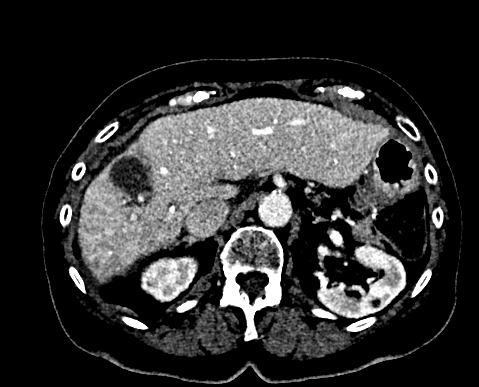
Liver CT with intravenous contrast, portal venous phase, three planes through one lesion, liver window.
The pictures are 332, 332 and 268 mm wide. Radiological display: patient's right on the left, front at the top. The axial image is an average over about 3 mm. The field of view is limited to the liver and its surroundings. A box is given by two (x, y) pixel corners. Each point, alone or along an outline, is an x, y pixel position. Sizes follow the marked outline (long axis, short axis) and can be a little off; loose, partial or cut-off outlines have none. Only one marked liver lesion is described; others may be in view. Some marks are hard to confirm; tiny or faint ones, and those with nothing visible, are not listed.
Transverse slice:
This slice shows a poorly enhancing, hypoattenuating mass in the right hepatic lobe, about 3.2 x 2.5 cm. Its attenuation is about 35 HU; the adjacent liver is about 105 HU. Its bounding box is (109, 156)-(151, 195).
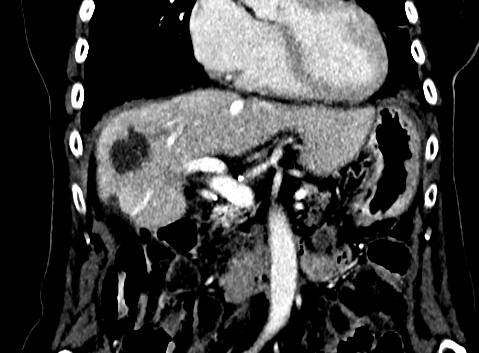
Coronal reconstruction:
3.4 x 2.8 cm. It lies within (110, 127)-(150, 174).
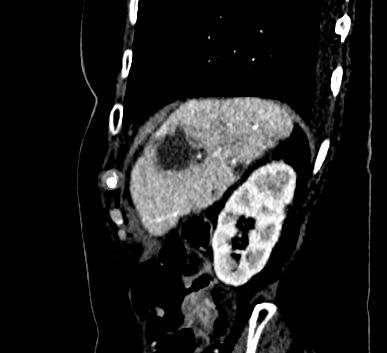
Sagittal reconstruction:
3.2 x 2.8 cm. It lies within (156, 127)-(194, 171).
Impression: The lesion has a longest axial diameter of 32 mm over all slices, spans 34 mm from top to bottom and holds about 12 mL.